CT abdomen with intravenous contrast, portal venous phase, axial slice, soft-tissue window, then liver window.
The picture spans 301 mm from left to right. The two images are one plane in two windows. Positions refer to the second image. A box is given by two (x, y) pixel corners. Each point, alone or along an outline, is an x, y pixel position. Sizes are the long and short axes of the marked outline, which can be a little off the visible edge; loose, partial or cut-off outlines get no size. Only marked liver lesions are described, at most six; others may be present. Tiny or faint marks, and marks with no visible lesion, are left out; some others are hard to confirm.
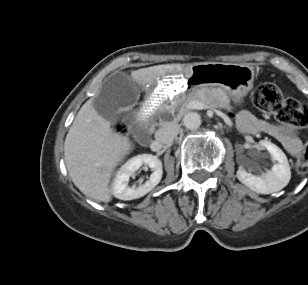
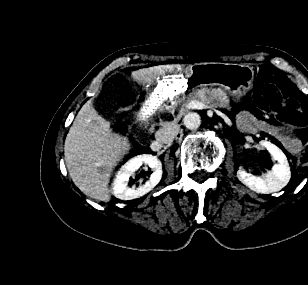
FINDINGS: There is a round hypoattenuating lesion in the right liver lobe, measuring about 11 x 9 mm. Its attenuation is about 85 HU; the adjacent liver is about 105 HU. Position: (98, 166)-(108, 174).
Conclusion: Round hypoattenuating lesion in the right liver lobe, 1.1 cm on this slice.